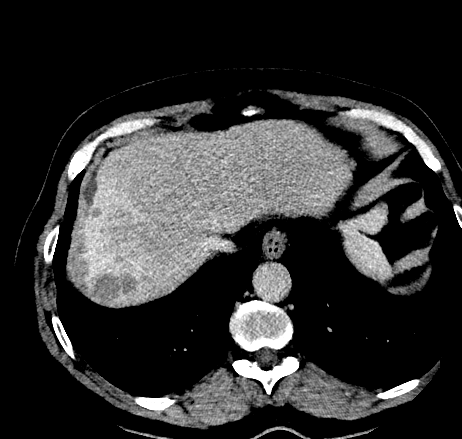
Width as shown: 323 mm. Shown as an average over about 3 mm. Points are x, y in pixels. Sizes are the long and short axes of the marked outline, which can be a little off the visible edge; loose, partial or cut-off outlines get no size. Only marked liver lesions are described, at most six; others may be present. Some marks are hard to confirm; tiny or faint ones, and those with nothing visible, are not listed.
CT abdomen, axial image, liver window.
There are three marked areas on this slice; they are parts of two liver lesions. (1a) 33 x 20 mm hypoattenuating part in the right liver lobe, posteriorly, at (106, 287). (1b) Mildly hypoattenuating part, in the right hepatic lobe, at (80, 269). (2) Hypoattenuating focal lesion, in the right lobe, at (96, 212). Part 1a is hypoattenuating to the liver parenchyma by about 30 HU (60 versus 90 HU).